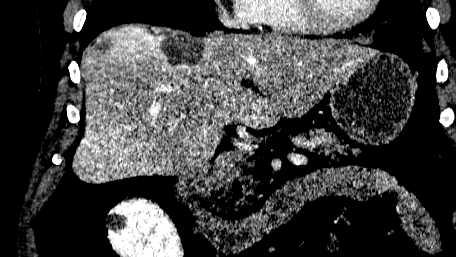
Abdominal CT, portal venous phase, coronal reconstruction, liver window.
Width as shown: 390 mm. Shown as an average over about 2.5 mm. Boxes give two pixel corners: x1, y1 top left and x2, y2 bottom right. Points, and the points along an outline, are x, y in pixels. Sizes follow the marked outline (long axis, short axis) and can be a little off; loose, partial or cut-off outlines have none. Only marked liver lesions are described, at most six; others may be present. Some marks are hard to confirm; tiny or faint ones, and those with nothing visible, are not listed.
Two focal liver lesions are marked on this plane. (1) 3.9 x 3.2 cm poorly enhancing, hypoattenuating lesion in the liver, abutting the liver capsule, within x1=161 y1=30 x2=203 y2=66. (2) Oval hypoattenuating focal lesion, 2.1 x 1.5 cm, in the right lobe, subcapsular, within x1=92 y1=36 x2=112 y2=57. Lesion 1's attenuation is about 45 HU; the adjacent liver is about 95 HU.